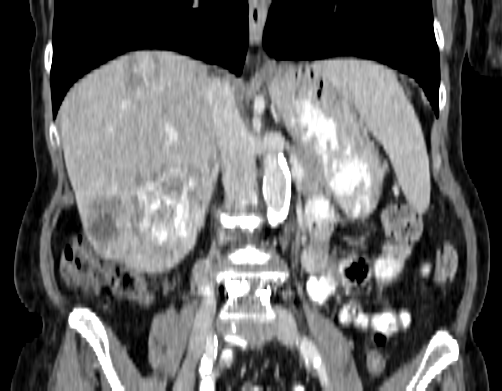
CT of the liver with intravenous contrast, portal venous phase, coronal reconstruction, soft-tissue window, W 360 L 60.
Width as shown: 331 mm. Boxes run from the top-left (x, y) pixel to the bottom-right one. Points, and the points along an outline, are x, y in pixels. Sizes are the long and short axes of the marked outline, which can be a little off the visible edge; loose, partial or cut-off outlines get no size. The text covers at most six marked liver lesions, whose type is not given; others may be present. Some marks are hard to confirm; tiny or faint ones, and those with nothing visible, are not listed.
FINDINGS: Two marked liver lesions are seen on this plane. (1) Large lobulated heterogeneously enhancing lesion, mostly in the right hepatic lobe, subcapsular, at (167, 210). (2) 31 by 25 mm mass lesion with heterogeneous contrast enhancement in the right hepatic lobe, abutting the liver capsule, within (125, 55) to (162, 90). Lesion 1 ranges from about 45 to 210 HU. It may consist of adjoining lesions.
Summary: Two liver lesions in the right lobe on this plane.